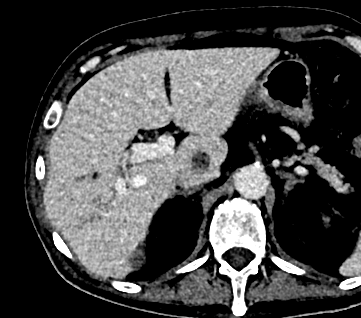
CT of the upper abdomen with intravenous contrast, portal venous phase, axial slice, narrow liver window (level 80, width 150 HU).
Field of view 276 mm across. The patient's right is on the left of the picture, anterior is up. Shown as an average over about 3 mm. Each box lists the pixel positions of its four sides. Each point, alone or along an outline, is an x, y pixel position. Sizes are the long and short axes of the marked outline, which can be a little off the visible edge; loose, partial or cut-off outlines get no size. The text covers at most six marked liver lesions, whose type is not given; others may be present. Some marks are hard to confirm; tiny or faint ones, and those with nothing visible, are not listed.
- Findings: Three focal liver lesions are marked on this slice. (1) Rounded poorly enhancing, hypoattenuating lesion, 17 by 15 mm, in the liver, within left=191, top=151, right=210, bottom=172. (2) Ovoid poorly enhancing, hypoattenuating lesion, in the right liver lobe, toward the back, subcapsular, at (136, 258). It is larger on the slices above. (3) 6 mm hypoattenuating lesion in the right liver lobe, within left=92, top=172, right=98, bottom=178. Lesion 3 is too small to characterize.
- Appearance: Lesion 1 measures about 45 HU against about 100 HU in the liver around it.
- Impression: Three liver lesions, the largest 1.7 cm on this slice. All are hypoattenuating to the liver.